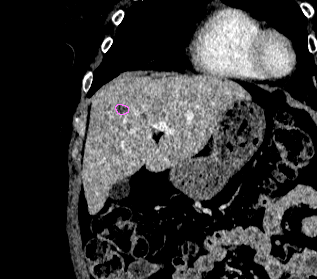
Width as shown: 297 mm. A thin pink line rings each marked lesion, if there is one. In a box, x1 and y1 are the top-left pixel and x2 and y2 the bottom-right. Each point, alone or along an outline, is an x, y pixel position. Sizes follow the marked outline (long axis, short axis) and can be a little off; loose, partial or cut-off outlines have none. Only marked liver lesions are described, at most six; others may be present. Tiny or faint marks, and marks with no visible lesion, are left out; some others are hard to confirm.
Liver CT with intravenous contrast, portal venous phase, coronal reconstruction, narrow liver window (level 80, width 200 HU).
{"findings": "An oval hypoattenuating focal lesion is seen in the liver; it measures about 1.1 x 0.8 cm on this plane.", "appearance": "It is hypoattenuating to the liver parenchyma by about 60 HU (35 versus 95 HU). Its margin is well defined.", "impression": "Oval hypoattenuating focal lesion in the liver, up to 1.1 cm here."}